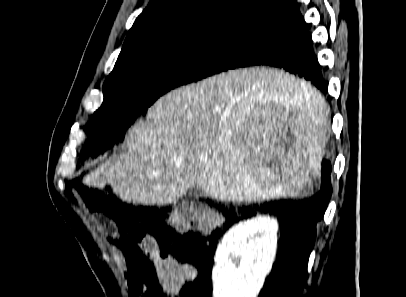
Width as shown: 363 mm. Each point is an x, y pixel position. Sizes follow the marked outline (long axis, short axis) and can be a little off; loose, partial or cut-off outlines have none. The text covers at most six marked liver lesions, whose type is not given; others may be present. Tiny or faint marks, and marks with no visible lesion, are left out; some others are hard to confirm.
CT abdomen with intravenous contrast, portal venous phase, sagittal reformatted image, liver window.
- Findings: There is a large slightly hypoattenuating lesion in the right liver lobe.
- Appearance: It measures about 80 HU against about 95 HU in the liver around it.
- Position: It lies at (273, 149).
- Impression: Large slightly hypoattenuating lesion in the right liver lobe on this plane.